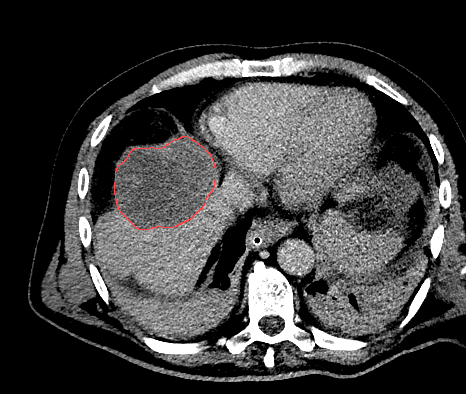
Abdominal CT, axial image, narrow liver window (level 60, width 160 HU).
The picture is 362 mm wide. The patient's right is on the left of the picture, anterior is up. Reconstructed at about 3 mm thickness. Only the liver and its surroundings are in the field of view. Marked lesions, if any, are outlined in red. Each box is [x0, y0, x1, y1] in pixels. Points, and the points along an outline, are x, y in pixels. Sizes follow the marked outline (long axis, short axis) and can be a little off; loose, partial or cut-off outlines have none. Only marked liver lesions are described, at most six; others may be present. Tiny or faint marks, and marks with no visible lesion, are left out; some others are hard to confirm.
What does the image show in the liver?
Hypoattenuating lesion mostly in the right hepatic lobe, about 82 by 67 mm.
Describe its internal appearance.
It measures about 40 HU against about 70 HU in the liver around it.